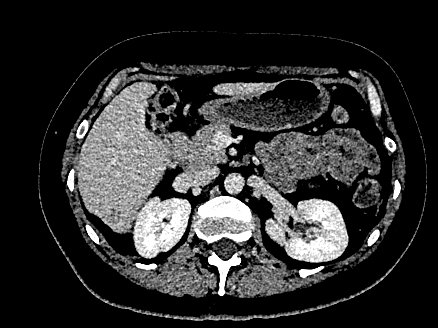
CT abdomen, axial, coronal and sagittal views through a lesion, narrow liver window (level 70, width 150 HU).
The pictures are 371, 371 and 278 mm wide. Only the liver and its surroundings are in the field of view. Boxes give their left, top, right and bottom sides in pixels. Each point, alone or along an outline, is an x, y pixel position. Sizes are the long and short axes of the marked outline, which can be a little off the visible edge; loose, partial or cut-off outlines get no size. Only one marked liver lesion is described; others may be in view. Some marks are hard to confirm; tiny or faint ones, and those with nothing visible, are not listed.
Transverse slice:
A rounded faintly hypoattenuating lesion is seen in the right lobe, posteriorly; it measures about 14 x 12 mm on this slice. It is hypoattenuating to the liver parenchyma by about 15 HU (70 versus 85 HU). Position: left=105, top=209, right=121, bottom=222.
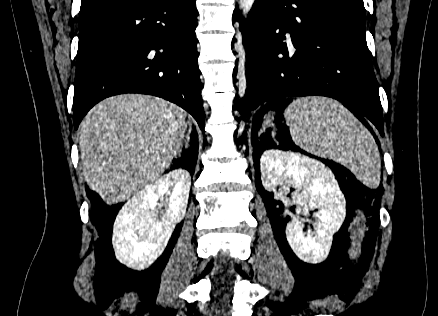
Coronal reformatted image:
It lies at (114, 192).
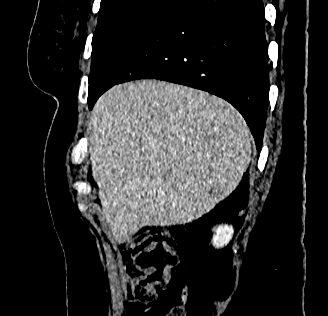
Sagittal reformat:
12 x 10 mm. Its bounding box is left=209, top=186, right=222, bottom=197.
Conclusion: Rounded faintly hypoattenuating lesion in the right lobe.